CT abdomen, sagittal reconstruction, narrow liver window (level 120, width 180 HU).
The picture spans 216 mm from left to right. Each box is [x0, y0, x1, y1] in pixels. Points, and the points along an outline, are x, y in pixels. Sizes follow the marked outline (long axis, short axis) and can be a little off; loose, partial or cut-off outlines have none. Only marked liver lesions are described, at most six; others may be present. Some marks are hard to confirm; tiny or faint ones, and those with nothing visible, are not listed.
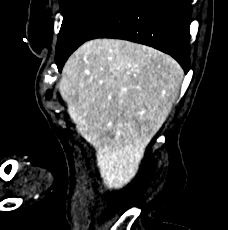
{"findings": "This plane shows an ovoid hypoattenuating lesion in the right hepatic lobe, about 10 x 6 mm.", "position": "[107, 131, 115, 138].", "impression": "Ovoid hypoattenuating lesion in the right hepatic lobe, up to 1.0 cm here."}